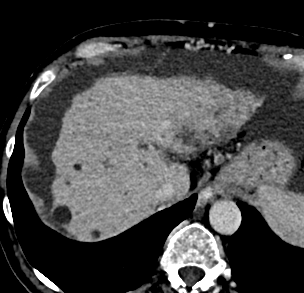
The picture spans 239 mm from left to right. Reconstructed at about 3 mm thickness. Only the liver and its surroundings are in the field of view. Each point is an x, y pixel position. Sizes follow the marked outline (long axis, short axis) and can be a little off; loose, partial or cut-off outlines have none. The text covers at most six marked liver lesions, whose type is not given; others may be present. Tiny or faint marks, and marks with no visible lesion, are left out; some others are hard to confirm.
Portal venous abdominal CT, axial image, narrow liver window (level 80, width 200 HU).
- Findings: This slice shows five marked liver lesions. (1) Hypoattenuating lesion mostly in the left hepatic lobe, at (189, 139). (2) Round hypoattenuating lesion, 16 by 15 mm, in the right liver lobe, posteriorly, at (61, 215). (3) 7 mm hypoattenuating focal lesion in the right hepatic lobe, toward the back, at (95, 233). (4) Hypoattenuating lesion, 6 mm, in the right hepatic lobe, at (77, 167). (5) Hypoattenuating lesion, 3 mm, in the right lobe, at (67, 182). Lesions 3, 4 and 5 are too small to characterize.
- Appearance: Lesion 1 is hypoattenuating to the liver parenchyma by about 25 HU (60 versus 85 HU).
- Impression: Five liver lesions in both lobes on this slice. All are hypoattenuating to the liver.